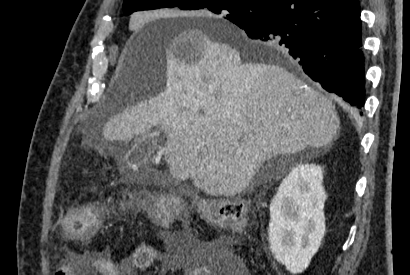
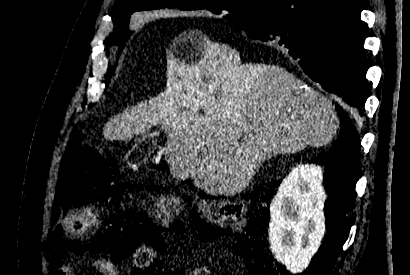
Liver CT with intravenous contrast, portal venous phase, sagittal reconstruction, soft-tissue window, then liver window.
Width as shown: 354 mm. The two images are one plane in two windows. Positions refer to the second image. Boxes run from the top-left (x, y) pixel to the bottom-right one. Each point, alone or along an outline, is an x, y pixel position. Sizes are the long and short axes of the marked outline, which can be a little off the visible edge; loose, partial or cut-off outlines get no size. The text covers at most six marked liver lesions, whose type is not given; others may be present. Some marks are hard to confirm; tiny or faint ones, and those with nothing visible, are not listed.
Five marked liver lesions are seen on this plane. (1) 3.3 x 2.9 cm poorly enhancing, hypoattenuating mass in the liver, outline 191,30 198,31 204,37 205,40 204,55 200,60 194,64 186,64 183,62 177,62 171,53 172,44 175,39 182,33. (2) Hypoattenuating lesion, 0.8 x 0.6 cm, in the right hepatic lobe, outline 203,76 210,76 209,81 207,82 203,81 202,79. (3) Hypoattenuating lesion, 0.8 x 0.6 cm, in the right lobe, outline 218,90 221,92 221,95 218,98 215,98 214,94. (4) Hypoattenuating lesion in the right hepatic lobe, at (241, 139). Only its margin lies in this plane. (5) Hypoattenuating lesion, in the right hepatic lobe, at (202, 111). At this size, lesion 2 is too small to characterize. Lesion 1 measures about 40 HU against about 100 HU in the liver around it.